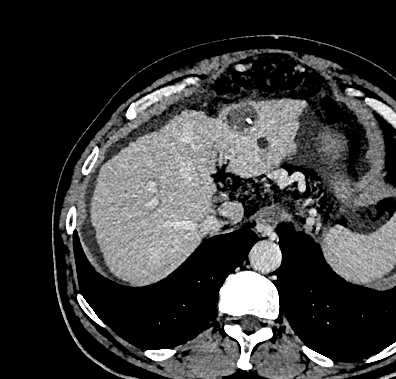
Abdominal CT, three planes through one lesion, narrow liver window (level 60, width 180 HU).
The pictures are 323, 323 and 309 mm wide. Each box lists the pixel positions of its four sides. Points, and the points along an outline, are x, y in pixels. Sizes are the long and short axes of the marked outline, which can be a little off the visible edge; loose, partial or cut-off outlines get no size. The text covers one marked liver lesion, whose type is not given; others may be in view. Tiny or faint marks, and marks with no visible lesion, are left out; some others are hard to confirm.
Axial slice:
This slice shows a rounded heterogeneous lesion in the liver, about 26 by 23 mm. A markedly hyperattenuating focus of over 500 HU lies within it at (248, 120). Its edge follows (241, 105) (249, 105) (255, 111) (255, 119) (252, 125) (242, 133) (232, 130) (225, 121) (227, 113) (232, 108).
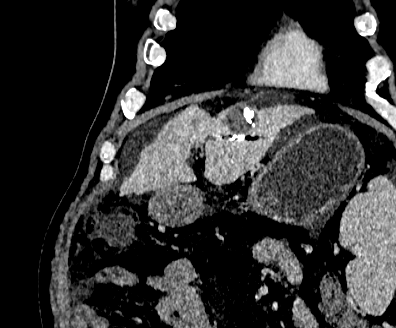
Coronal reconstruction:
26 by 24 mm. Its outline runs through (236, 105) (241, 105) (242, 107) (249, 108) (254, 111) (255, 119) (251, 128) (247, 133) (240, 134) (234, 133) (225, 124) (225, 119) (228, 111) (231, 108) (235, 107).
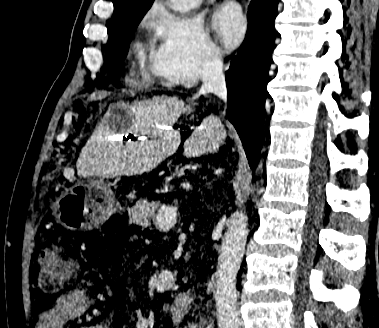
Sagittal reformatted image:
25 by 22 mm. Its outline runs through (119, 105) (125, 105) (130, 109) (133, 115) (132, 124) (125, 133) (112, 133) (107, 128) (105, 119) (109, 111) (115, 107) (118, 107).
Impression: The lesion spans 25 mm transverse, 24 mm anteroposterior and 24 mm craniocaudal, volume about 7.2 mL.